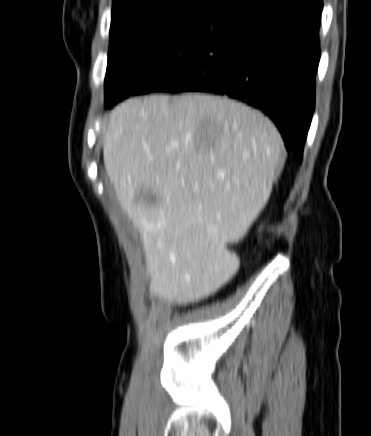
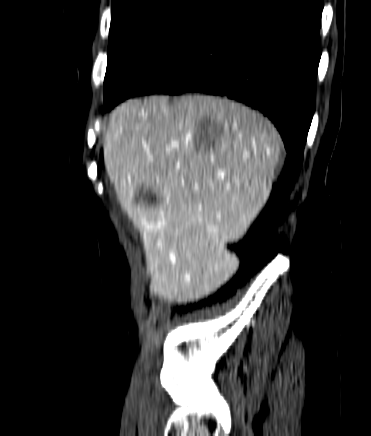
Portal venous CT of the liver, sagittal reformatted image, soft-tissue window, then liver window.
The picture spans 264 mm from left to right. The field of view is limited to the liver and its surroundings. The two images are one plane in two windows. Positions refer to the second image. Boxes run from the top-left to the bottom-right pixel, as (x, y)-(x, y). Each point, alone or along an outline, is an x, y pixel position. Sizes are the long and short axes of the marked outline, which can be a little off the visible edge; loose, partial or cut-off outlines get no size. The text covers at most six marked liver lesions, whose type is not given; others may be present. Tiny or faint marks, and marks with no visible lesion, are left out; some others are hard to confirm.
FINDINGS: Two focal liver lesions are marked on this plane. (1) Rounded hypoattenuating lesion, 24 by 21 mm, in the right hepatic lobe, within (193, 120)-(222, 150). (2) Hypoattenuating lesion, in the right hepatic lobe, at (146, 196). Lesion 1's attenuation is about 85 HU; the adjacent liver is about 110 HU.
Conclusion: Multiple liver lesions in the right lobe.